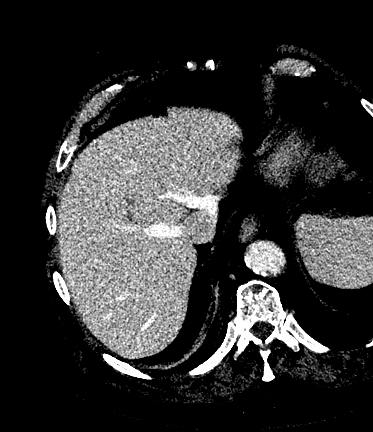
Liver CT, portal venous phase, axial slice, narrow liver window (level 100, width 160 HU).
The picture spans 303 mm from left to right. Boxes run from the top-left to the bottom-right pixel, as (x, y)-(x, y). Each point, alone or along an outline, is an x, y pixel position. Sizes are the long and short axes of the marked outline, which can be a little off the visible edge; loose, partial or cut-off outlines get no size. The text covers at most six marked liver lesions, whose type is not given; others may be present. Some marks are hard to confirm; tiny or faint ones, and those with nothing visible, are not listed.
On this image: An oval poorly enhancing, hypoattenuating lesion is seen in the left lobe. It is larger on the slices below. Its attenuation is about 55 HU; the adjacent liver is about 120 HU. Location on the image: (321, 170).
Impression: Oval poorly enhancing, hypoattenuating lesion in the left lobe.